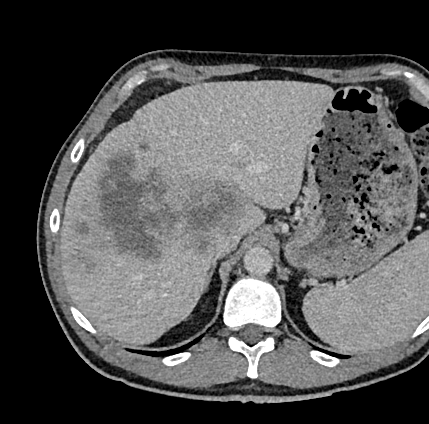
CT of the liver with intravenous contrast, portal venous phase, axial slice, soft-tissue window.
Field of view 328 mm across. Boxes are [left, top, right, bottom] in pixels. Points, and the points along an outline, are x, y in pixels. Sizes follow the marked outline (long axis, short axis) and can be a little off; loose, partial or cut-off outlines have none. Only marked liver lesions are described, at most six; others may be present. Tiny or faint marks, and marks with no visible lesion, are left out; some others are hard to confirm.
On this image: This slice shows three marked areas, which belong to two liver lesions. (1a) Hypoattenuating part, 134 by 84 mm overall, in the liver, outline 121,152 133,154 139,172 157,168 172,183 210,176 236,187 246,201 237,232 218,236 214,249 202,254 177,240 166,241 156,260 120,254 102,246 94,235 76,233 73,227 77,222 95,225 98,178 107,160. (1b) Hypoattenuating part, in the right hepatic lobe, at (79, 260). (2) Hypoattenuating lesion, 8 by 6 mm, in the liver, outline 143,142 148,145 148,148 146,150 143,150 139,147 139,145. Lesion 2 is too small to characterize. Part 1a measures about 45 HU against about 90 HU in the liver around it. It enhances only in part, measuring from about 10 to 80 HU. It may consist of adjoining lesions.
IMPRESSION: Multiple liver lesions in both lobes, up to 13.4 cm here. All are hypoattenuating to the liver.